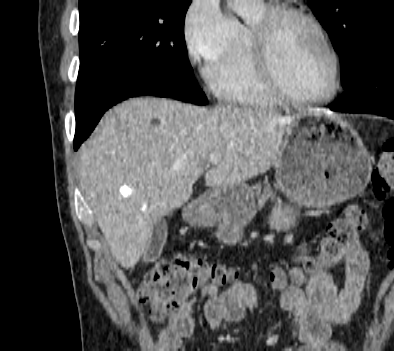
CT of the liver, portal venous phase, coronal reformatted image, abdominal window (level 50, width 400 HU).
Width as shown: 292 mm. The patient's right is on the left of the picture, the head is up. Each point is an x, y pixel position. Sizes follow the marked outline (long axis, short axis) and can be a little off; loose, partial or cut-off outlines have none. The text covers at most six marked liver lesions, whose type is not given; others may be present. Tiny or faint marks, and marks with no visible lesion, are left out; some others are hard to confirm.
{"findings": "This plane shows at least two marked liver lesions. (1) Markedly hyperattenuating lesion, 1.0 x 0.8 cm, in the right liver lobe, at (125, 190). (2) Hypoattenuating lesion, 0.7 cm, in the liver, at (155, 122). At this size, lesion 2 is too small to characterize.", "appearance": "A markedly hyperattenuating focus of over 300 HU lies within lesion 1.", "impression": "Multiple liver lesions, up to 1.0 cm here."}